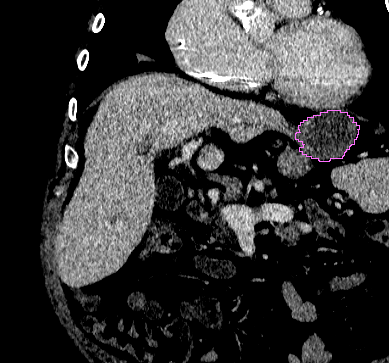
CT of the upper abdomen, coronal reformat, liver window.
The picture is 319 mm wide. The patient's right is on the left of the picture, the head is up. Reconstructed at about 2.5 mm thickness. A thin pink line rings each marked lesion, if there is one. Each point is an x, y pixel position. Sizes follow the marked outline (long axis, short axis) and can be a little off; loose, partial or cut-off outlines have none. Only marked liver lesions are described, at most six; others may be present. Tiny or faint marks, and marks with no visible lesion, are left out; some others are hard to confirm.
There is a hypoattenuating lesion in the left liver lobe, measuring about 52 x 39 mm. It is hypoattenuating to the liver parenchyma by about 55 HU (45 versus 100 HU).